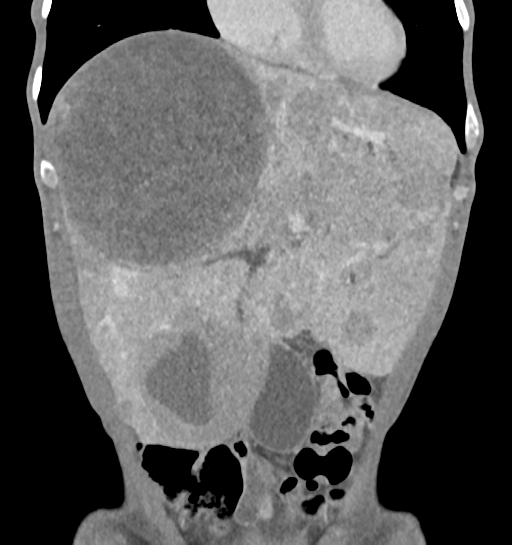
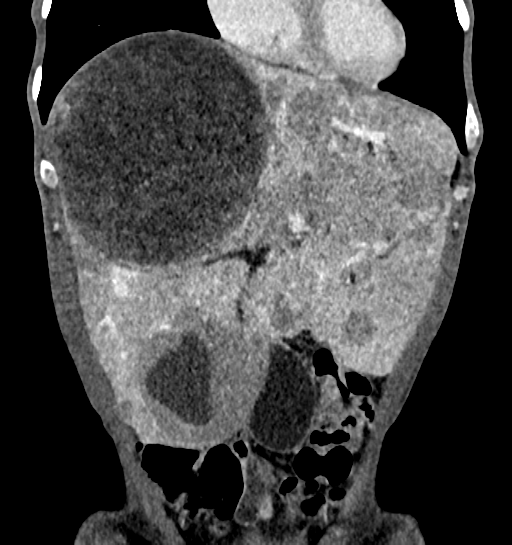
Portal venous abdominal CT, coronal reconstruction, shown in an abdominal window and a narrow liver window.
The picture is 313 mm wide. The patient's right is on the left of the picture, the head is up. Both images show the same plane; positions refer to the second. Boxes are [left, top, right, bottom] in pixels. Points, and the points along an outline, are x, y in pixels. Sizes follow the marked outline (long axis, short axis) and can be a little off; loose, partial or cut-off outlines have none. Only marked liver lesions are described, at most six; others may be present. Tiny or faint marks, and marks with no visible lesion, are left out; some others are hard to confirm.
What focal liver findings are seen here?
This plane shows at least nine marked areas, which belong to at least six liver lesions. (1a) Large poorly enhancing, hypoattenuating part in the liver, abutting the liver capsule, at (161, 142). (2a) 8.8 x 8.1 cm hypoattenuating part in the liver, subcapsular, outline 186,306 197,308 203,319 243,330 262,347 260,380 249,406 242,407 245,424 229,431 221,446 170,446 162,441 149,413 150,401 140,400 141,379 133,378 145,342 157,342 158,330 178,330 177,316. (3) 3.3 x 3.0 cm round hypoattenuating lesion in the left lobe, outline 304,88 314,88 319,92 326,93 334,103 334,117 332,122 329,127 321,131 312,140 304,140 295,135 287,125 287,101 292,95 300,92. (4a) Mildly hypoattenuating part in the left hepatic lobe, at (412, 190). (1b) Faintly hypoattenuating part, in the left liver lobe, at (306, 199). (2b) Ovoid hypoattenuating part, 2.2 x 1.4 cm, in the liver, outline 278,294 282,296 283,303 293,314 292,325 290,328 284,329 283,331 282,329 275,328 272,325 271,320 273,299.
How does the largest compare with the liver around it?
Part 1a is hypoattenuating to the liver parenchyma by about 70 HU (35 versus 105 HU).